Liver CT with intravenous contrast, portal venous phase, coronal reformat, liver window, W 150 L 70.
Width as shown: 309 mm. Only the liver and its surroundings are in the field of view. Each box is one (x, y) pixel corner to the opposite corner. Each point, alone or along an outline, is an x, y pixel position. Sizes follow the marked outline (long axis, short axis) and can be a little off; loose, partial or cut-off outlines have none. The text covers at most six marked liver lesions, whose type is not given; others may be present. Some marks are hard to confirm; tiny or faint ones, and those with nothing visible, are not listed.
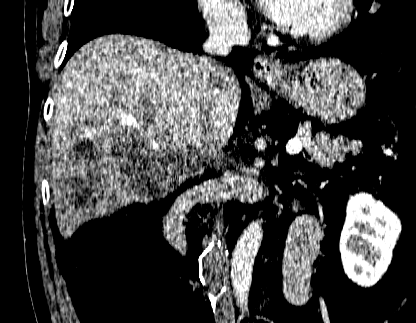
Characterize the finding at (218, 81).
Hypoattenuating, poorly enhancing focal lesion in the liver, about 10 x 9 mm. Its attenuation is about 55 HU; the adjacent liver is about 90 HU.
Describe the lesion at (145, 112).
Hypoattenuating lesion in the right liver lobe, about 21 x 13 mm. It is hypoattenuating to the liver parenchyma by about 30 HU (60 versus 90 HU).
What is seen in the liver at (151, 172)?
Large lobulated hypoattenuating lesion in the right lobe. It measures about 45 HU against about 80 HU in the liver around it. It enhances only in part, measuring from about 15 to 80 HU. Its outline is notched, as when neighboring lesions touch.